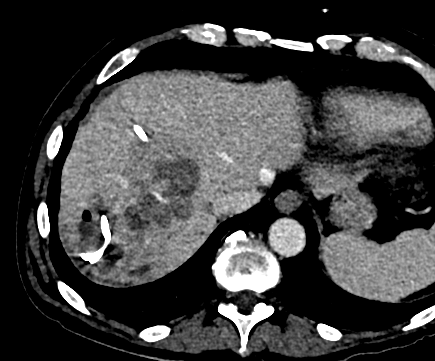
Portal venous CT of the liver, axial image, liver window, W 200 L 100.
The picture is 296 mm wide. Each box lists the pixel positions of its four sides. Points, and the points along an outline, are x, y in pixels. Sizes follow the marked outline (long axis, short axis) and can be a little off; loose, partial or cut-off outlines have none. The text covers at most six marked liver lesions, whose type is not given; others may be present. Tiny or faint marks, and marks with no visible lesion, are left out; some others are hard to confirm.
{"findings": "One marked liver lesion appears as three separate parts on this slice. (1a) Large hypoattenuating part, mostly in the right hepatic lobe, at (161, 189). (1b) Hypoattenuating part in the right liver lobe, posteriorly, at (90, 239). (1c) Hypoattenuating part in the right liver lobe, toward the back, at (143, 270).", "appearance": "Part 1a is hypoattenuating to the liver parenchyma by about 35 HU (70 versus 105 HU). It shows heterogeneous contrast enhancement, from about 45 to 110 HU."}